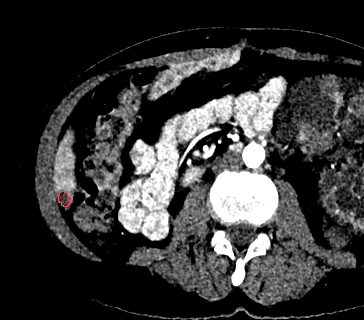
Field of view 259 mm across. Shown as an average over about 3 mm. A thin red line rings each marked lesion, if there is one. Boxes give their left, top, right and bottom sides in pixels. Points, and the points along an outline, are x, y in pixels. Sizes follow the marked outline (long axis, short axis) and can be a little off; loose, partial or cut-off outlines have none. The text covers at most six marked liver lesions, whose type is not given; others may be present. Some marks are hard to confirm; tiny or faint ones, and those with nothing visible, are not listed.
CT of the liver, transverse slice, liver window.
Findings: An oval lesion is seen in the right lobe; it measures about 1.0 x 0.7 cm on this slice.
Summary: Oval lesion, 1.0 cm, in the right lobe.